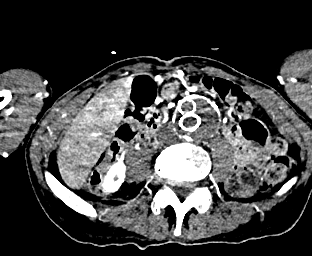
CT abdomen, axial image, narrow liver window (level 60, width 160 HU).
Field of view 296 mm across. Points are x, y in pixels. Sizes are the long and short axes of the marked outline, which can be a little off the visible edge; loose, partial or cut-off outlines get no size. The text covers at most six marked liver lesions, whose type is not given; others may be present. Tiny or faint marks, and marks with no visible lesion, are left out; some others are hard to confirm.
Findings: There is a lesion in the right hepatic lobe. This slice passes near its lower end. Position: (112, 88).
Impression: Lesion in the right hepatic lobe on this slice.